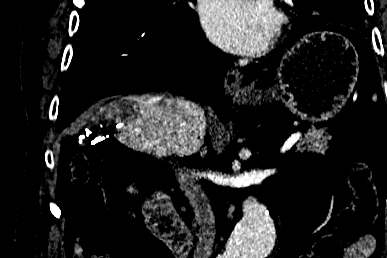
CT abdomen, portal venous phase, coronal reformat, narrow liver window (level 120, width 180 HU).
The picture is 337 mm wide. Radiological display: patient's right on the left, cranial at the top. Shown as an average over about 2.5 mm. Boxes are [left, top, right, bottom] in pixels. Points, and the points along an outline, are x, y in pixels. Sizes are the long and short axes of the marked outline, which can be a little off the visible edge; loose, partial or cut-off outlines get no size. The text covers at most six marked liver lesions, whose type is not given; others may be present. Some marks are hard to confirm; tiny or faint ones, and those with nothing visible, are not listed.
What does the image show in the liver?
A hypoattenuating lesion is seen in the liver.
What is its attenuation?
It measures about 70 HU against about 125 HU in the liver around it.
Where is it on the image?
It lies at (128, 109).